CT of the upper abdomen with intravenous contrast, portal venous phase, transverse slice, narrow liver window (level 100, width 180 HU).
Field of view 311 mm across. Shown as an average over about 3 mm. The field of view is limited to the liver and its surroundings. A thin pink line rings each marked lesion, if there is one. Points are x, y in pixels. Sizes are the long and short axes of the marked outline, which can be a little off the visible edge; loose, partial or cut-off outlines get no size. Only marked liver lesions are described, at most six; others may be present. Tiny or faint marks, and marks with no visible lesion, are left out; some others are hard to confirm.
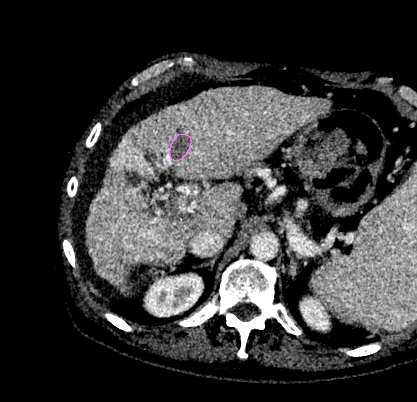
{"findings": "An ovoid hypoattenuating lesion is seen in the liver; it measures about 20 by 12 mm on this slice.", "appearance": "It measures about 75 HU against about 115 HU in the liver around it.", "impression": "Ovoid hypoattenuating lesion in the liver, 2.0 cm on this slice."}